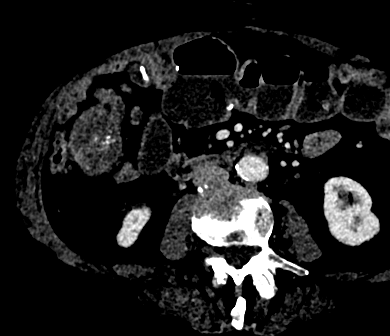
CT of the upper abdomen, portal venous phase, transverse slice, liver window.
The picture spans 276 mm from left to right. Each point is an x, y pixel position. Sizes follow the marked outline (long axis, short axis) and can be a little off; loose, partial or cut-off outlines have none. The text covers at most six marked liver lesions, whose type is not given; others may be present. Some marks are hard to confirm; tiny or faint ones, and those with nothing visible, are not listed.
This slice shows an oval lesion in the right liver lobe, abutting the liver capsule. It is larger on the slices above. It is partially enhancing, ranging from about 35 to 85 HU. Position: (95, 137).